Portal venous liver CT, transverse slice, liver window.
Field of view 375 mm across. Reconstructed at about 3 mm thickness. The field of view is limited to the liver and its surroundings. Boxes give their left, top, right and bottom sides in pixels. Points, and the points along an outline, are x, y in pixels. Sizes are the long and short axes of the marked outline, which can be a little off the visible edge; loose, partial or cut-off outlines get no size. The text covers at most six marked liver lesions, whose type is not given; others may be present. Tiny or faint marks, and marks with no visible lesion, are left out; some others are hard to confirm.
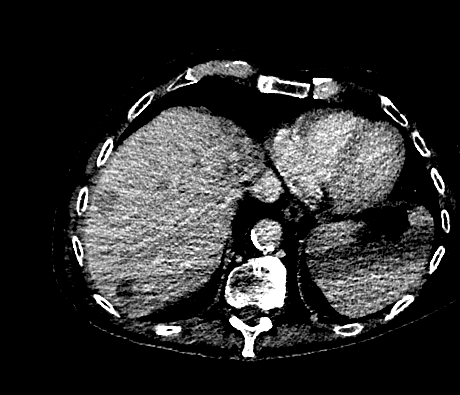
- Findings: This slice shows four marked liver lesions. (1) Hypoattenuating mass lesion, in the left hepatic lobe, at (247, 156). This slice passes near its upper end. (2) 20 by 17 mm rounded hypoattenuating focal lesion in the right liver lobe, outline (104, 190) (113, 191) (117, 196) (115, 202) (108, 210) (99, 209) (94, 202) (96, 195). (3) Poorly enhancing, hypoattenuating focal lesion, 18 by 16 mm, in the right lobe, posteriorly, outline (123, 280) (132, 280) (136, 285) (135, 293) (127, 299) (123, 299) (117, 294) (117, 286). (4) Rounded hypoattenuating lesion in the right hepatic lobe, at (162, 185). It is larger on the slices below.
- Appearance: Lesion 1's attenuation is about 70 HU; the adjacent liver is about 95 HU. It may consist of adjoining lesions.
- Impression: Four liver lesions in both lobes on this slice. All are hypoattenuating to the liver.